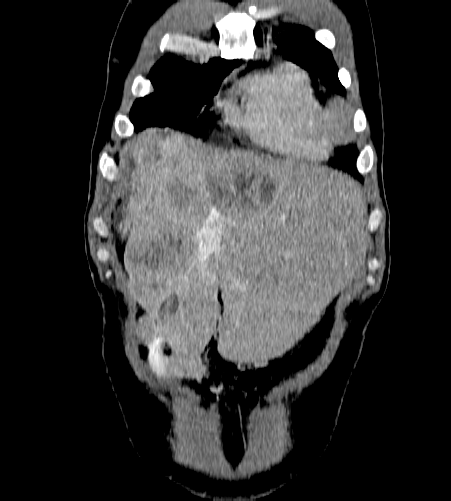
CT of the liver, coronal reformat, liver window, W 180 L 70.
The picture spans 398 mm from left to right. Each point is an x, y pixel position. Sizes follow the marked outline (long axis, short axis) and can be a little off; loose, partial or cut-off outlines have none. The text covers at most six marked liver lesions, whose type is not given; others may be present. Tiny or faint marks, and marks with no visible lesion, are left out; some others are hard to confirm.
At least four marked liver lesions are seen on this plane. (1) 64 x 58 mm hypoattenuating mass lesion in the left hepatic lobe, at (241, 188). (2) Large lobulated mildly hypoattenuating lesion, in the liver, at (155, 258). (3) Faintly hypoattenuating lesion, in the liver, at (181, 196). (4) Oval hypoattenuating lesion, 22 x 15 mm, in the liver, at (170, 305). Lesion 1 measures about 65 HU against about 85 HU in the liver around it.